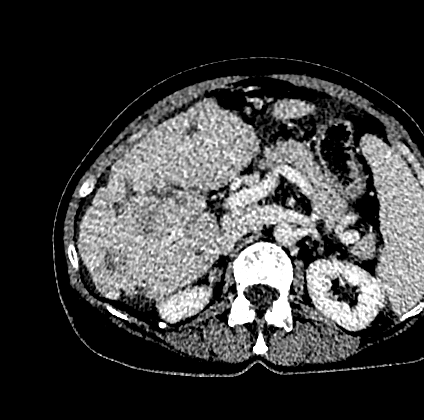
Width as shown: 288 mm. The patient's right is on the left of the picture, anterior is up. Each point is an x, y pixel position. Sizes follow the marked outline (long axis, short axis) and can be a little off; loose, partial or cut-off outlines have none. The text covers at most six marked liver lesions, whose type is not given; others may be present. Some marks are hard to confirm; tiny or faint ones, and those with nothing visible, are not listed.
Liver CT, portal venous phase, transverse slice, liver window.
Description: This slice shows at least three marked liver lesions. (1) Lobulated faintly hypoattenuating mass in the right liver lobe, at (147, 212). It is larger on the slices above. (2) 12 x 8 mm hypoattenuating, poorly enhancing focal lesion in the right liver lobe, at (110, 265). (3) Hypoattenuating lesion in the liver, at (193, 129). Lesion 1's attenuation is about 80 HU; the adjacent liver is about 95 HU. It shows heterogeneous contrast enhancement, from about 45 to 105 HU. Its outline is notched, as when neighboring lesions touch.
IMPRESSION: Multiple liver lesions. All are hypoattenuating to the liver.